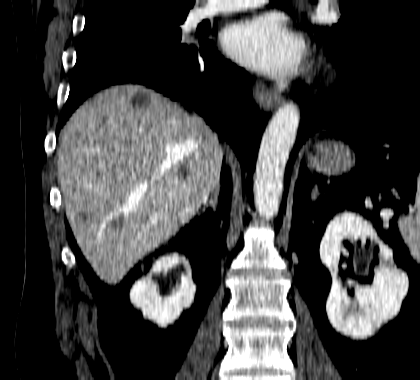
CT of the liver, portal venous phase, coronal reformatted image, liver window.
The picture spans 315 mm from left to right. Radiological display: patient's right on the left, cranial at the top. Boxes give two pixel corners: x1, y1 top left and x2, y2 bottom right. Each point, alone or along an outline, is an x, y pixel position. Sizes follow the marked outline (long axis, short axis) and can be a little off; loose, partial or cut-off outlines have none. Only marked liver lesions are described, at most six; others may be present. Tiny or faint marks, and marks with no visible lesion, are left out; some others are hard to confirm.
Findings: This plane shows at least four marked liver lesions. (1) 16 by 15 mm round poorly enhancing, hypoattenuating lesion in the right lobe, outline 134,92 148,92 148,107 132,107 130,100 131,96 134,95. (2) 13 by 9 mm ovoid hypoattenuating, poorly enhancing lesion in the right hepatic lobe, outline 180,164 187,164 189,172 187,179 182,179 182,176 178,175 178,168 180,167. (3) Hypoattenuating focal lesion, 11 by 9 mm, in the right liver lobe, outline 114,216 123,216 123,223 121,224 121,227 113,227 111,220 114,219. (4) 8 mm hypoattenuating lesion in the right hepatic lobe, outline 79,212 88,212 88,219 80,219. Lesion 1 measures about 55 HU against about 105 HU in the liver around it.
Conclusion: Multiple liver lesions in the right lobe, up to 1.6 cm here. All are hypoattenuating to the liver.